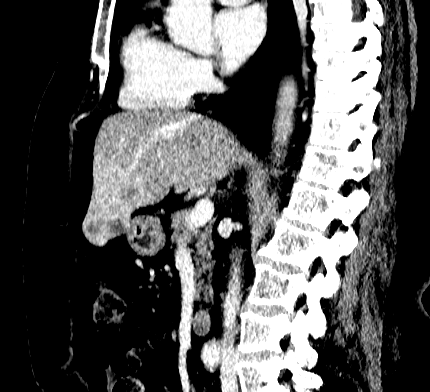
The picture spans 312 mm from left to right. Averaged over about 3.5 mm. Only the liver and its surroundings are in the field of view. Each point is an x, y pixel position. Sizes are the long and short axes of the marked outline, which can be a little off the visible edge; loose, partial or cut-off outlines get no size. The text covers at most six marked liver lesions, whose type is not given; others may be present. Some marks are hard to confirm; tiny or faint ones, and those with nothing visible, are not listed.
Abdominal CT, portal venous phase, sagittal reformatted image, liver window.
{"findings": "This plane shows a hypoattenuating lesion in the left hepatic lobe, about 9 mm.", "position": "(116, 227).", "impression": "Hypoattenuating lesion in the left hepatic lobe, 9 mm on this plane."}